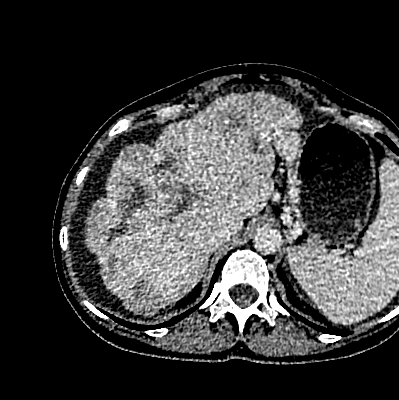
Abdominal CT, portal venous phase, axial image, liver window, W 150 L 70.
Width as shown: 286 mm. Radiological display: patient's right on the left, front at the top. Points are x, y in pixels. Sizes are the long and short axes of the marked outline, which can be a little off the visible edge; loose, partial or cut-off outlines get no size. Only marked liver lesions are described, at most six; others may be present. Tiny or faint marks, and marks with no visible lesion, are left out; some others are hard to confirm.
FINDINGS: This slice shows at least three marked liver lesions. (1) Large hypoattenuating mass lesion mainly in the right lobe, at (136, 194). (2) Faintly hypoattenuating lesion in the left liver lobe, at (233, 124). (3) Hypoattenuating focal lesion, in the right hepatic lobe, at (114, 267). Lesion 1's attenuation is about 65 HU; the adjacent liver is about 90 HU. It enhances only in part, measuring from about 30 to 100 HU. Its outline is notched, as when neighboring lesions touch.
IMPRESSION: Multiple liver lesions in both lobes. All are hypoattenuating to the liver.